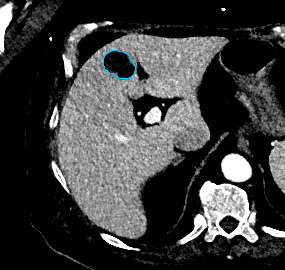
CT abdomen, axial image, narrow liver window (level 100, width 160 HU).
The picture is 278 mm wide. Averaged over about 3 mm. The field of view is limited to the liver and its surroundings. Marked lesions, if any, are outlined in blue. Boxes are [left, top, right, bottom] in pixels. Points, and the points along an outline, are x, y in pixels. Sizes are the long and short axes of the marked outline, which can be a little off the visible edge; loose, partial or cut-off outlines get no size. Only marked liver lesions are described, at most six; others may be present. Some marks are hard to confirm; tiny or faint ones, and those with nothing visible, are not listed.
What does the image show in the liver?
An oval hypoattenuating focal lesion is seen mainly in the right lobe; it measures about 32 by 23 mm on this slice.
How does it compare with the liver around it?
It is well circumscribed.